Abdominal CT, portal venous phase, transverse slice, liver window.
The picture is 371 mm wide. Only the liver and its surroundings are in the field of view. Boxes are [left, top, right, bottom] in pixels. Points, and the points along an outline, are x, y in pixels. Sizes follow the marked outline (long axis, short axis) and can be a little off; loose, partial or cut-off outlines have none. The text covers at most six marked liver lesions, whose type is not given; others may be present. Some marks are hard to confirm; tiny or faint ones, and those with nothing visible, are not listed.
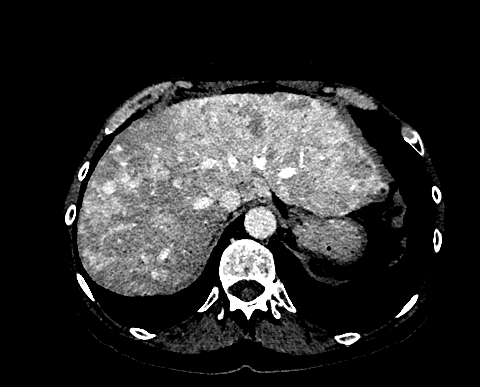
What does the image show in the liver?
This slice shows at least six marked areas, which belong to at least five liver lesions. (1) Mildly hypoattenuating mass, in the left lobe, at (350, 163). (2a) Lobulated hypoattenuating part, 29 by 15 mm overall, in the left liver lobe, outline 242,104 248,105 252,110 257,111 261,114 263,131 260,136 255,136 249,131 247,127 249,121 248,116 243,115 239,112 239,106. (3) Hypoattenuating lesion, in the left lobe, subcapsular, at (293, 103). This slice passes near its upper end. (4) Hypoattenuating lesion in the liver, at (246, 186). (2b) Hypoattenuating part, 10 by 8 mm, in the left lobe, outline 270,148 274,151 275,154 271,160 267,160 265,154 266,151. (5) Focal lesion in the left liver lobe, at (319, 145).
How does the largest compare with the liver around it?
Lesion 1 measures about 115 HU against about 130 HU in the liver around it.